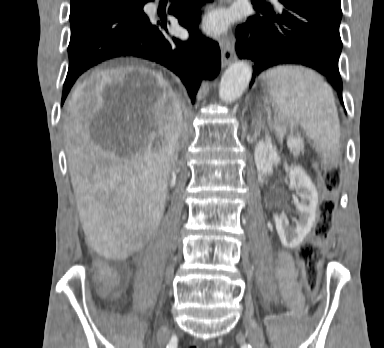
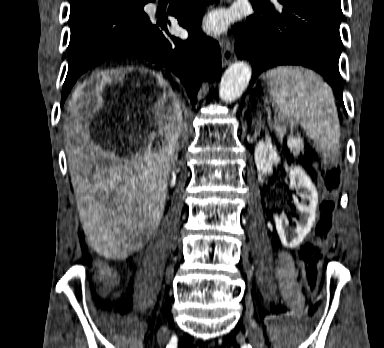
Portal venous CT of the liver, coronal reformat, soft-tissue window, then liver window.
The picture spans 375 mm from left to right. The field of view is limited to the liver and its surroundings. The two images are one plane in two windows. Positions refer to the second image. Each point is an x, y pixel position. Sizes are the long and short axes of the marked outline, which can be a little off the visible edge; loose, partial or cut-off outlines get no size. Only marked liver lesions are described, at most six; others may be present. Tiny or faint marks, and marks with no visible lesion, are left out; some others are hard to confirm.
This plane shows at least three marked liver lesions. (1) Large hypoattenuating mass lesion in the right lobe, at (125, 112). (2) Hypoattenuating mass lesion in the right liver lobe, at (107, 198). (3) Mildly hypoattenuating lesion, in the right liver lobe, at (136, 239). Lesion 1's attenuation is about 30 HU; the adjacent liver is about 85 HU. It is partially enhancing, ranging from about 10 to 85 HU.